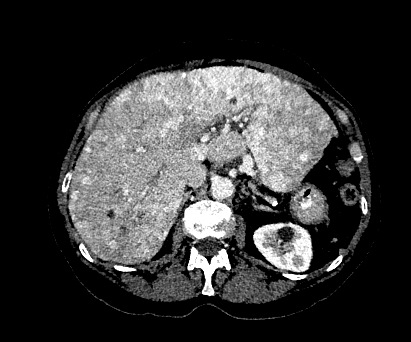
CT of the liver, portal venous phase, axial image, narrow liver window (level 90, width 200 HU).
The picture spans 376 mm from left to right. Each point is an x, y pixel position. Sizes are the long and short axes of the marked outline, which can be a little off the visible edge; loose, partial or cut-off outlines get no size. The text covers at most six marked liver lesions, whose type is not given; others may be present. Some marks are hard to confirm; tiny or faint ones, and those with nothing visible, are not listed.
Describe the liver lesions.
There are at least six marked areas on this slice; they are parts of at least three liver lesions. (1a) Part in the left liver lobe, at (252, 83). (1b) Slightly hypoattenuating part in the liver, at (156, 115). (1c) Hypoattenuating part, in the left hepatic lobe, at (278, 116). (2) Hypoattenuating lesion, 7 mm, in the right liver lobe, at (110, 213). (3) Hypoattenuating lesion, 8 x 6 mm, in the left hepatic lobe, at (233, 100). (1d) Hypoattenuating part, in the liver, at (127, 107). At this size, lesions 2 and 3 are too small to characterize.